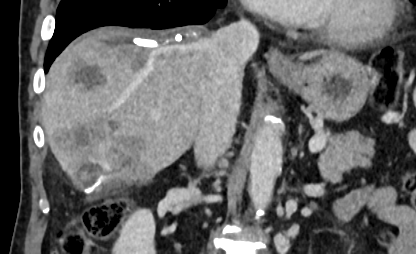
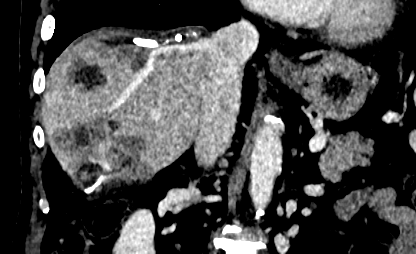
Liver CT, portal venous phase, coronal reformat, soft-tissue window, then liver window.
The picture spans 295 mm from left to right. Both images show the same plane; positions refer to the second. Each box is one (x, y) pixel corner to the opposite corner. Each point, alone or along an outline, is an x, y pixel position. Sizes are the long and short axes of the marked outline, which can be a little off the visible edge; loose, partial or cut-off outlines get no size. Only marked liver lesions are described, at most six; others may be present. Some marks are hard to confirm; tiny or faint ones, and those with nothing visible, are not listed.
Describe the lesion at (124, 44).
Large lesion in the right hepatic lobe, subcapsular.
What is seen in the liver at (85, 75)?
Poorly enhancing, hypoattenuating focal lesion in the right hepatic lobe, about 26 by 19 mm. It measures about 35 HU against about 100 HU in the liver around it.
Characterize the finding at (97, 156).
Hypoattenuating lesion in the right liver lobe, subcapsular, about 74 by 55 mm. It is hypoattenuating to the liver parenchyma by about 30 HU (75 versus 105 HU). It enhances only in part, measuring from about 35 to 115 HU.